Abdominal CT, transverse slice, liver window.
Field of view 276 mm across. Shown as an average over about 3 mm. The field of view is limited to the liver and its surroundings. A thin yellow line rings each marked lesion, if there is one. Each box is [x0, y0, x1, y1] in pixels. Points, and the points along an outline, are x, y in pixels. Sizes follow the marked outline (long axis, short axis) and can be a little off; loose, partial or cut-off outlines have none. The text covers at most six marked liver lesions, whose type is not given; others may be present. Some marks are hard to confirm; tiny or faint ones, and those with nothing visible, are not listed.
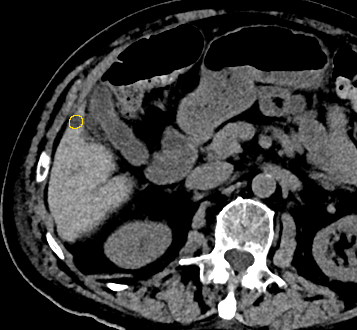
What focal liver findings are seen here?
A rounded hypoattenuating lesion is seen in the right hepatic lobe, subcapsular; it measures about 1.0 x 0.9 cm on this slice.
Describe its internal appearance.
Its attenuation is about 10 HU; the adjacent liver is about 50 HU.